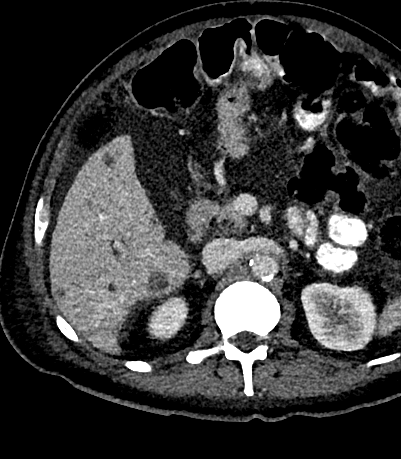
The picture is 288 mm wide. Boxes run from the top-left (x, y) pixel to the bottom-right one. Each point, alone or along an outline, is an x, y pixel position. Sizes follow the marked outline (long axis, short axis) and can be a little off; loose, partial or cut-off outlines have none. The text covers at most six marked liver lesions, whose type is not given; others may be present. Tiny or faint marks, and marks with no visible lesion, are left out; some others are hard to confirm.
CT of the liver, portal venous phase, transverse slice, liver window.
{"findings": "At least four marked liver lesions are seen on this slice. (1) 16 by 15 mm poorly enhancing, hypoattenuating lesion in the right lobe, within (149, 271) to (168, 291). (2) Rounded hypoattenuating, poorly enhancing lesion, 10 by 8 mm, in the right lobe, anteriorly, within (103, 153) to (114, 165). (3) Hypoattenuating lesion, 7 mm, in the right liver lobe, within (56, 290) to (64, 297). (4) Hypoattenuating lesion, 5 mm, in the right lobe, within (109, 285) to (114, 290). At this size, lesions 3 and 4 are too small to characterize.", "appearance": "Lesion 1 is hypoattenuating to the liver parenchyma by about 45 HU (55 versus 100 HU).", "impression": "Multiple liver lesions in the right lobe, up to 1.6 cm here. All are hypoattenuating to the liver."}